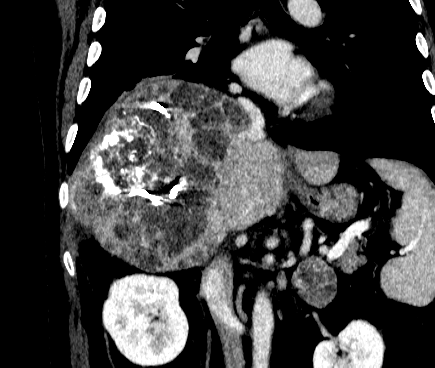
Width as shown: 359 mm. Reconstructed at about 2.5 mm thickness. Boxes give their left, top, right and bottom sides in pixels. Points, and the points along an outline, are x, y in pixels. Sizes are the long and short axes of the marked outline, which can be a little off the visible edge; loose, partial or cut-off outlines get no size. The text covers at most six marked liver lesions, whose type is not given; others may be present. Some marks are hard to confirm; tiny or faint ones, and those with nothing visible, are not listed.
CT of the upper abdomen with intravenous contrast, portal venous phase, coronal reformat, liver window, W 200 L 100.
On this image: Large lobulated heterogeneous mass mainly in the right lobe, subcapsular. Its outline is notched, as when neighboring lesions touch. A markedly hyperattenuating focus of over 1000 HU lies within it at (142, 192). It lies at (147, 174).
Conclusion: Large lobulated heterogeneous mass mainly in the right lobe.